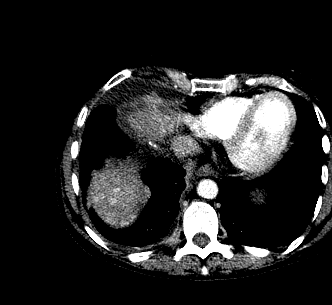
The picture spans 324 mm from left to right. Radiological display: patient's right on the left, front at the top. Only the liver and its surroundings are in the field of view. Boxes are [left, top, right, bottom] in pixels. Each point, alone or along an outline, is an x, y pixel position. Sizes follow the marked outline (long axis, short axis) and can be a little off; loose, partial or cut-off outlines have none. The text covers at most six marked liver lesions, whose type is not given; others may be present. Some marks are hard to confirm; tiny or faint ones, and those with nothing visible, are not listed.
Abdominal CT, axial image, narrow liver window (level 80, width 160 HU).
{"findings": "Hypoattenuating lesion in the right liver lobe, posteriorly. It is larger on the slices below.", "position": "It lies at (124, 226).", "impression": "Hypoattenuating lesion in the right liver lobe on this slice."}